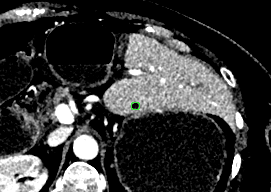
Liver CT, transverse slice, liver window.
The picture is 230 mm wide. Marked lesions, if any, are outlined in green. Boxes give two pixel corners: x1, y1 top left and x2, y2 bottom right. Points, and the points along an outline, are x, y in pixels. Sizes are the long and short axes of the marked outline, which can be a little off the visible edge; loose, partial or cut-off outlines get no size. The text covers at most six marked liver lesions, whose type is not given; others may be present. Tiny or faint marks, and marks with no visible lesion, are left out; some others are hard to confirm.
{"findings": "There is a hypoattenuating lesion in the liver, measuring about 6 mm. It is too small to characterize.", "impression": "Hypoattenuating lesion in the liver, 6 mm on this slice."}